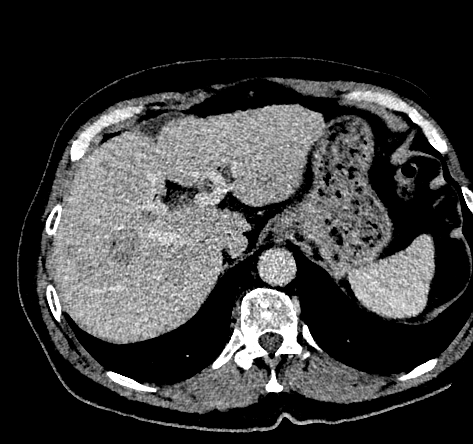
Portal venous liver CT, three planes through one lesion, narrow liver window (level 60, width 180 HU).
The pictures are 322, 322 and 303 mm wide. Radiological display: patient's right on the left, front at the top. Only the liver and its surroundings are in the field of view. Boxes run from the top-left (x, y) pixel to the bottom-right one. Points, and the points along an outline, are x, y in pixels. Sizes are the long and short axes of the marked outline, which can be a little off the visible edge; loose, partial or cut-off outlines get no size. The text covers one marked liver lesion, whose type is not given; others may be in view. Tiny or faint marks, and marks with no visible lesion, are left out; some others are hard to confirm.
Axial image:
There is a rounded faintly hypoattenuating lesion in the right hepatic lobe, measuring about 23 x 21 mm. Its attenuation is about 65 HU; the adjacent liver is about 80 HU. Location on the image: (108, 232) to (137, 262).
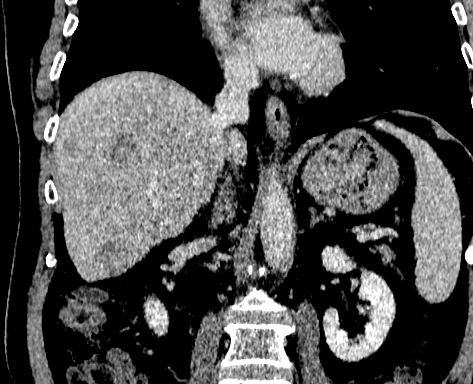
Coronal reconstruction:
23 x 22 mm. Location on the image: (108, 132) to (138, 163).
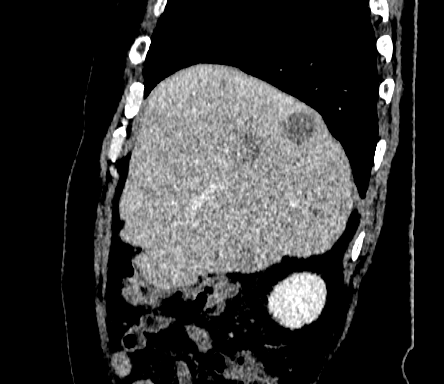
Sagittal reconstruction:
It lies at (247, 147).
Conclusion: Rounded faintly hypoattenuating lesion in the right hepatic lobe.